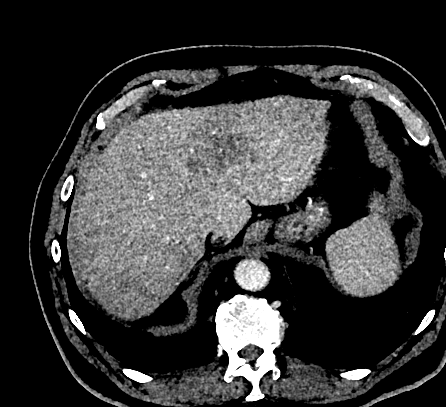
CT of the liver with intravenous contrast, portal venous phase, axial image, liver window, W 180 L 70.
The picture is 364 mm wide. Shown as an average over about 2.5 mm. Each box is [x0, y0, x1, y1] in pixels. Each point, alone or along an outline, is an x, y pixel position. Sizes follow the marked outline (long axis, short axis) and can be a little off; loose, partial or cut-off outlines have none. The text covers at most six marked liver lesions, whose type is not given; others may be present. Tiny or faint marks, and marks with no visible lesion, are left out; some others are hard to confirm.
At least three marked liver lesions are seen on this slice. (1) Large hypoattenuating mass lesion in the left lobe, at (218, 146). (2) Hypoattenuating focal lesion, in the liver, at (220, 241). (3) Hypoattenuating lesion, 4 mm, in the right hepatic lobe, within [84, 232, 89, 236]. At this size, lesion 3 is too small to characterize. Lesion 1's attenuation is about 65 HU; the adjacent liver is about 85 HU.